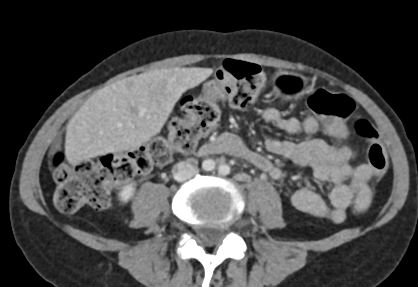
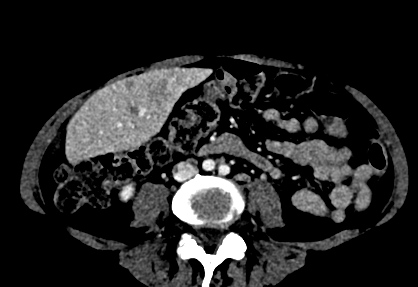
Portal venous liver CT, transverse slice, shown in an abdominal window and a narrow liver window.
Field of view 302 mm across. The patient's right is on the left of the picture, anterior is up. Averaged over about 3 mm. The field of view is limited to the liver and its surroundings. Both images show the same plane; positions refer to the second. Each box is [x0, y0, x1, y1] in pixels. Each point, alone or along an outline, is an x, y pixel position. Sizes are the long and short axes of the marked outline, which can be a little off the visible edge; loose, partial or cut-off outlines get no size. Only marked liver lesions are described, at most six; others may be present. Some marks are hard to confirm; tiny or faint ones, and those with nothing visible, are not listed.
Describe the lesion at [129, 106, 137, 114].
Hypoattenuating lesion in the liver, about 7 by 5 mm. It is too small to characterize.
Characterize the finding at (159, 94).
Mildly hypoattenuating lesion in the liver. It measures about 90 HU against about 105 HU in the liver around it.